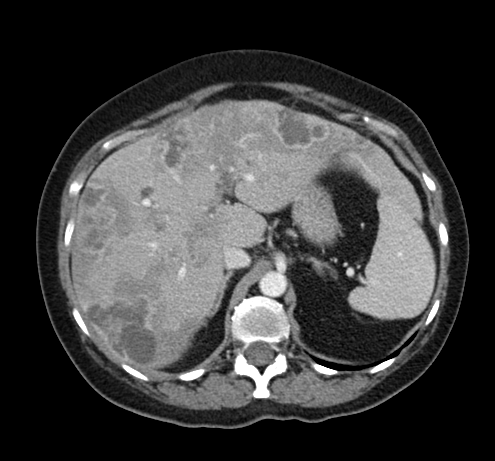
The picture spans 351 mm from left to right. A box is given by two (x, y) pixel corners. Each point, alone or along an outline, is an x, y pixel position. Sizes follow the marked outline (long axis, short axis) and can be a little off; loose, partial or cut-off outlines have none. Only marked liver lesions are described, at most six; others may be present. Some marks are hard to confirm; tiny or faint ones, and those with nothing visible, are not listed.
CT abdomen, transverse slice, abdominal window (level 50, width 400 HU).
{"findings": "There are seven marked areas on this slice; they are parts of four liver lesions. (1) Large hypoattenuating lesion, mainly in the left lobe, at (286, 128). (2a) Large hypoattenuating part, in the right hepatic lobe, at (125, 327). (2b) Hypoattenuating part, in the right lobe, at (102, 213). (2c) Hypoattenuating part in the right hepatic lobe, at (202, 229). (2d) Hypoattenuating part in the right lobe, at (158, 223). (3) Hypoattenuating lesion, in the right lobe, toward the back, at (189, 326). It is larger on the slices above.", "appearance": "Lesion 1 is hypoattenuating to the liver parenchyma by about 25 HU (70 versus 95 HU). It is heterogeneous, ranging from about 25 to 100 HU. It could be a cluster of lesions or two adjacent lesions that have merged.", "impression": "Multiple liver lesions in both lobes. All are hypoattenuating to the liver."}